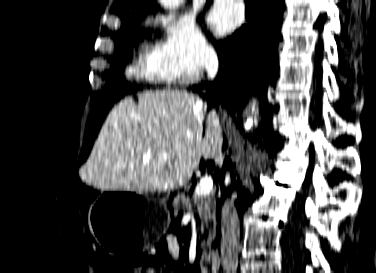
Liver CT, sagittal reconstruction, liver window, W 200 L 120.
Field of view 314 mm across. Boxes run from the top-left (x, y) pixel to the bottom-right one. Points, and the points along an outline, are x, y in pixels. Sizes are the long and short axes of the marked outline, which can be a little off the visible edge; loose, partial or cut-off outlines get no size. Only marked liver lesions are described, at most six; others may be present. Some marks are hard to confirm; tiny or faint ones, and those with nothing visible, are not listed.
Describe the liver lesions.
This plane shows a hypoattenuating focal lesion in the liver, about 7 x 3 mm.
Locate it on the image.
Its bounding box is (133, 96) to (138, 104).